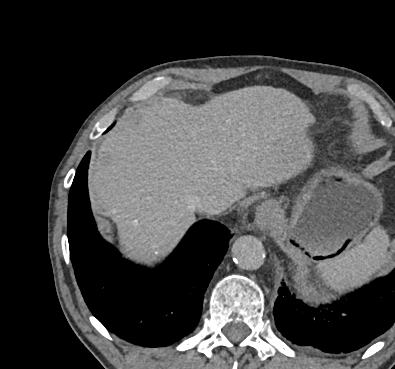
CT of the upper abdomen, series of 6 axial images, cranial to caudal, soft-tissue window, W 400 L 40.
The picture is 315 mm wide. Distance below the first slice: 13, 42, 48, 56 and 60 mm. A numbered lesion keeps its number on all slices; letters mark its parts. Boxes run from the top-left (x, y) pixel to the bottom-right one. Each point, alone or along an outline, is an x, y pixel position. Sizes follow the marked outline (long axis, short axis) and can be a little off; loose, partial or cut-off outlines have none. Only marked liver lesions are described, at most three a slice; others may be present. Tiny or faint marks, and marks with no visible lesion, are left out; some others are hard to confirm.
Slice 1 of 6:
(1) A rounded hypoattenuating lesion is seen in the liver; it measures about 14 by 13 mm on this slice. Its attenuation is about 55 HU; the adjacent liver is about 75 HU. Location on the image: (126, 111) to (141, 127).
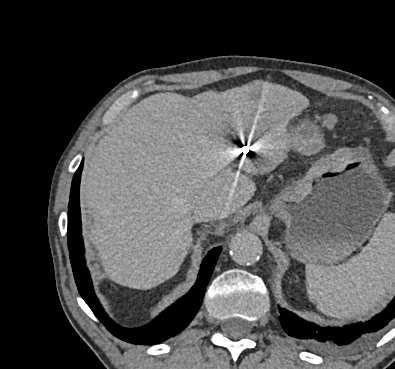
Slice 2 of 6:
(2) Hypoattenuating lesion in the left hepatic lobe, abutting the liver capsule, about 15 by 12 mm. It measures about 50 HU against about 75 HU in the liver around it. Position: (247, 83) to (261, 100).
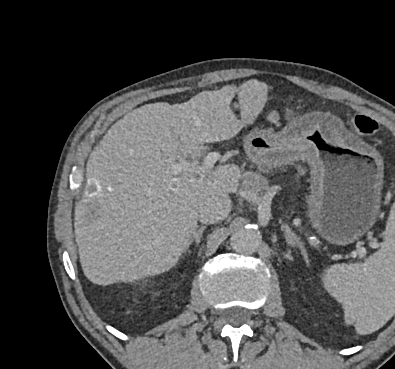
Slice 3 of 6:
This slice shows two marked liver lesions. (3) 18 by 16 mm hypoattenuating lesion in the right lobe, within (81, 202) to (101, 223). (4) Hypoattenuating focal lesion in the right hepatic lobe, at (92, 188). Lesion 3 is hypoattenuating to the liver parenchyma by about 25 HU (55 versus 80 HU).
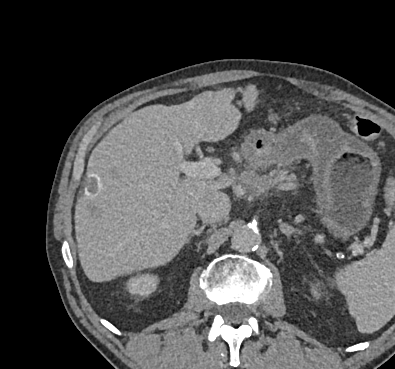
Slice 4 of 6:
At least two marked liver lesions are seen on this slice. (3) 14 by 11 mm hypoattenuating lesion in the right liver lobe, within (85, 204) to (100, 218). (4) Hypoattenuating focal lesion in the right liver lobe, at (92, 185). Lesion 3 measures about 55 HU against about 75 HU in the liver around it.
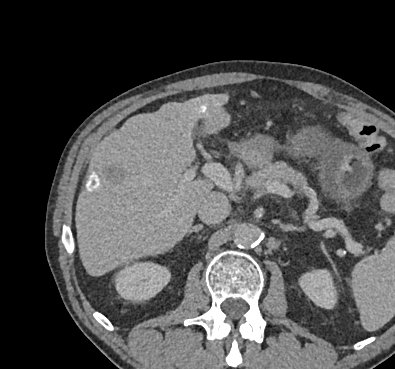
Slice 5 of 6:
Two marked liver lesions are seen on this slice. (5) Oval hypoattenuating lesion, 20 by 15 mm, in the right liver lobe, within (102, 165) to (126, 183). (4) Hyperattenuating focal lesion in the right lobe, at (92, 183). Lesion 5's attenuation is about 50 HU; the adjacent liver is about 80 HU.
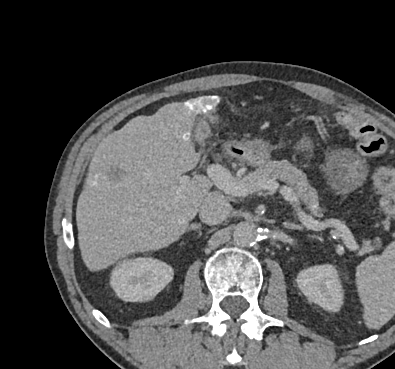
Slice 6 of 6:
Two marked liver lesions are seen on this slice. (6) Hyperattenuating focal lesion, 26 by 13 mm, in the left liver lobe, within (186, 95) to (217, 110). (5) Hypoattenuating focal lesion, 17 by 14 mm, in the right hepatic lobe, within (105, 166) to (125, 182). Lesion 6 measures about 130 HU against about 70 HU in the liver around it.
Impression: Six marked liver lesions are seen on these slices in both lobes. The largest by volume has a longest axial diameter of 20 mm over all slices, spans 17 mm from top to bottom and holds about 2.6 mL.